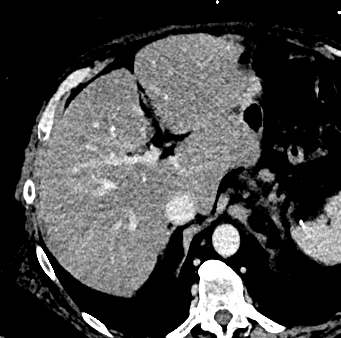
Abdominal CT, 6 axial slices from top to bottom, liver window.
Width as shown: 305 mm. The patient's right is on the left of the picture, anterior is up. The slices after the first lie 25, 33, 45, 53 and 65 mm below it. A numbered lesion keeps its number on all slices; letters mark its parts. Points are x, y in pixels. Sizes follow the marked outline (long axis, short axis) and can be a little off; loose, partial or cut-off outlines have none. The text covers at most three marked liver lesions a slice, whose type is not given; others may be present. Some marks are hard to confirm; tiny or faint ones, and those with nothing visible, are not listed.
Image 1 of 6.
No focal liver lesion is marked on this slice. Liver attenuation is about 60 HU.
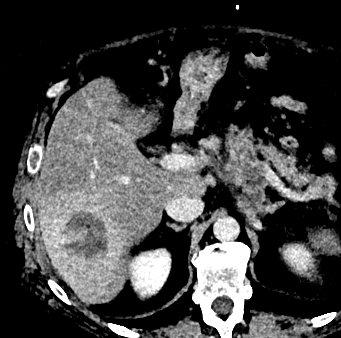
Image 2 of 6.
(1) A lobulated hypoattenuating mass is seen in the right hepatic lobe, toward the back. This slice passes near its upper end. It measures about 35 HU against about 80 HU in the liver around it. It may consist of adjoining lesions. Position: (92, 242).
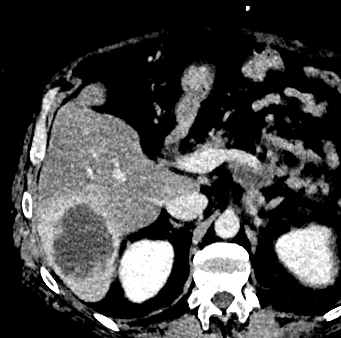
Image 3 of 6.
(1) Hypoattenuating lesion in the right hepatic lobe, about 66 by 54 mm. It measures about 25 HU against about 80 HU in the liver around it.
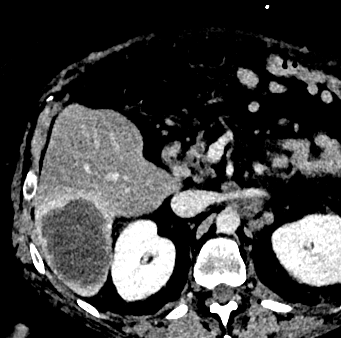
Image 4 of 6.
(1) An oval hypoattenuating lesion is seen in the right hepatic lobe; it measures about 77 by 58 mm on this slice. It measures about 20 HU against about 75 HU in the liver around it.
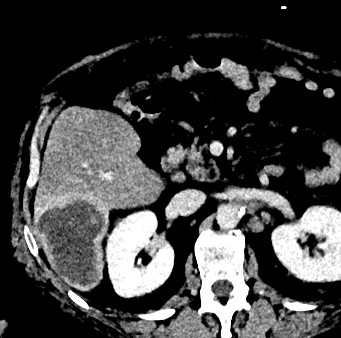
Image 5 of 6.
(1) A hypoattenuating lesion is seen in the right hepatic lobe; it measures about 77 by 57 mm on this slice. It is hypoattenuating to the liver parenchyma by about 50 HU (20 versus 70 HU).
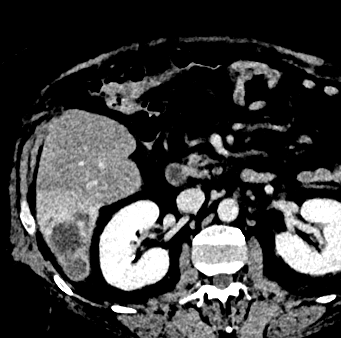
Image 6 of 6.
(1) A hypoattenuating lesion is seen in the right hepatic lobe, posteriorly, abutting the liver capsule; it measures about 59 by 33 mm on this slice. It measures about 35 HU against about 65 HU in the liver around it. It is heterogeneous, ranging from about 10 to 75 HU.
IMPRESSION: The scan holds one marked liver lesion in the right lobe.